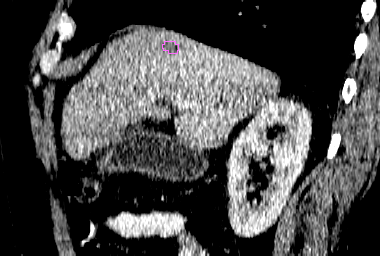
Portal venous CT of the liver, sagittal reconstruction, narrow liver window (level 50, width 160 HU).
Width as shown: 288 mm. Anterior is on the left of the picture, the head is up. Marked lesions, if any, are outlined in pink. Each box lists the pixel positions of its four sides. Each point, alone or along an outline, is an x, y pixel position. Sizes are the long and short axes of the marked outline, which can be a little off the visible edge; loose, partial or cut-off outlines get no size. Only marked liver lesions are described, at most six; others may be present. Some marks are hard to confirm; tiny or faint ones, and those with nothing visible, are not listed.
{"findings": "Hypoattenuating lesion in the liver, about 11 x 8 mm.", "appearance": "It measures about 50 HU against about 75 HU in the liver around it.", "impression": "Hypoattenuating lesion, 1.1 cm, in the liver."}